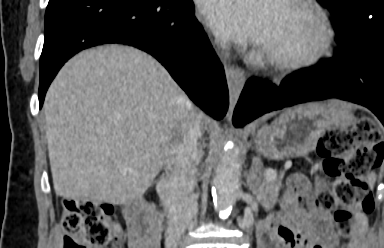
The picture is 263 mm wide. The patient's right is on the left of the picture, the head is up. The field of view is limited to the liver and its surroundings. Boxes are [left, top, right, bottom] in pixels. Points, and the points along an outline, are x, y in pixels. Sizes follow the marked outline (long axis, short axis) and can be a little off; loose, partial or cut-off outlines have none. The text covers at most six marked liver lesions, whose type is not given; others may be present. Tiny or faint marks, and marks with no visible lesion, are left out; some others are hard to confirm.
Portal venous CT of the liver, coronal reconstruction, abdominal window (level 60, width 360 HU).
- Findings: This plane shows a hypoattenuating, poorly enhancing focal lesion in the liver.
- Appearance: Its attenuation is about 55 HU; the adjacent liver is about 95 HU.
- Position: It lies at (176, 136).
- Impression: Hypoattenuating, poorly enhancing focal lesion in the liver on this plane.